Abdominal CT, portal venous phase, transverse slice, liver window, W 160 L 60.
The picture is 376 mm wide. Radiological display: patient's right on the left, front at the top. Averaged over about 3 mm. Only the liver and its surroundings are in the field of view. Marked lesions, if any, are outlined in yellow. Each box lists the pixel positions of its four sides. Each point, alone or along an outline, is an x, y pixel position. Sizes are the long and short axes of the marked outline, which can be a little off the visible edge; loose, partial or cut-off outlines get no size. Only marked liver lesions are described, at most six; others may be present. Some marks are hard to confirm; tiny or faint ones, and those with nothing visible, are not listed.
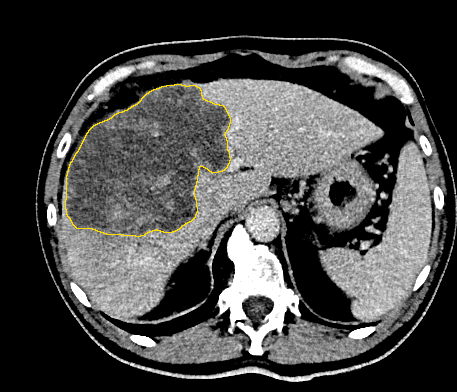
Description: A poorly enhancing, hypoattenuating mass is seen mainly in the right lobe; it measures about 156 x 108 mm on this slice. It is hypoattenuating to the liver parenchyma by about 45 HU (35 versus 80 HU).
Impression: Poorly enhancing, hypoattenuating mass mainly in the right lobe, up to 15.6 cm here.